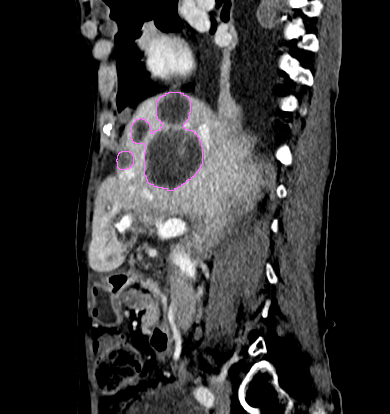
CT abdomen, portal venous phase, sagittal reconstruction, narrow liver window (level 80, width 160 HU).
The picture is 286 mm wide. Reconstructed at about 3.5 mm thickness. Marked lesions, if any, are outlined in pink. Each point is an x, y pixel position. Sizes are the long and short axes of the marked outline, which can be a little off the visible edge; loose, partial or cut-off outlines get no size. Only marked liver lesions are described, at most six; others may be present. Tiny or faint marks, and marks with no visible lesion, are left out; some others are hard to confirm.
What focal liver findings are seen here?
Two marked liver lesions are seen on this plane. (1) Hypoattenuating, poorly enhancing mass in the liver, 71 x 51 mm overall, at (173, 155). (2) 14 x 12 mm round hypoattenuating lesion in the liver, at (125, 159).
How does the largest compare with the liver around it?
Lesion 1's attenuation is about 45 HU; the adjacent liver is about 105 HU. It could be a cluster of lesions or two adjacent lesions that have merged. It is well circumscribed.